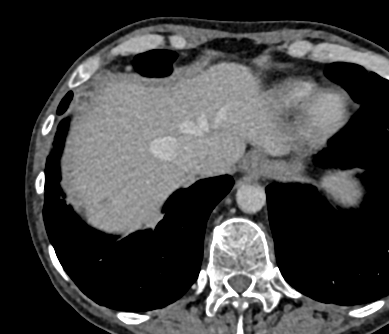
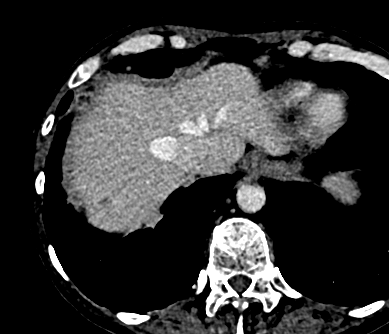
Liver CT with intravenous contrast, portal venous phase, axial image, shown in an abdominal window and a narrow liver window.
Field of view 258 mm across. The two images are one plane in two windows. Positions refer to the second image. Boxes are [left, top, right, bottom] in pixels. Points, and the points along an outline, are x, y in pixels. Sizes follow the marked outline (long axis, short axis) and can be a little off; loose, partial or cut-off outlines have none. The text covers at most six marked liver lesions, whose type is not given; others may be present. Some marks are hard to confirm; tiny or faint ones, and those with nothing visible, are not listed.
Hypoattenuating lesion in the right hepatic lobe, about 6 mm. At this size it is too small to characterize. Its outline runs through 103,198 107,198 109,200 109,202 105,205 102,205 100,202.